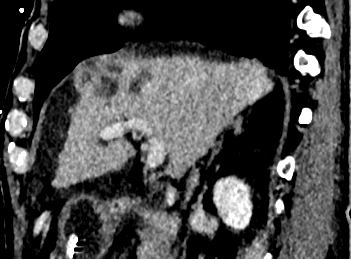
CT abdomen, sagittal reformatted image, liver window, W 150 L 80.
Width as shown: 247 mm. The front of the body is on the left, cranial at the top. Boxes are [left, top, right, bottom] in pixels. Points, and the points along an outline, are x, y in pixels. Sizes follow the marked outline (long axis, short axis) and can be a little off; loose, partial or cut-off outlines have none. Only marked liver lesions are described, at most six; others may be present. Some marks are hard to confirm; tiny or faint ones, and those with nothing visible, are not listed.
One marked liver lesion appears as at least two separate parts on this plane. (1a) Hypoattenuating part, 33 x 28 mm, in the liver, subcapsular, outline 113,57 118,63 122,65 122,72 117,75 118,84 116,93 110,99 105,100 97,96 90,81 83,79 79,73 79,68 80,65 89,58 109,60. (1b) 20 x 13 mm hypoattenuating part in the liver, outline 139,67 143,67 148,71 150,74 150,80 143,85 138,93 133,93 129,89 129,84 134,71. Part 1a measures about 60 HU against about 95 HU in the liver around it.